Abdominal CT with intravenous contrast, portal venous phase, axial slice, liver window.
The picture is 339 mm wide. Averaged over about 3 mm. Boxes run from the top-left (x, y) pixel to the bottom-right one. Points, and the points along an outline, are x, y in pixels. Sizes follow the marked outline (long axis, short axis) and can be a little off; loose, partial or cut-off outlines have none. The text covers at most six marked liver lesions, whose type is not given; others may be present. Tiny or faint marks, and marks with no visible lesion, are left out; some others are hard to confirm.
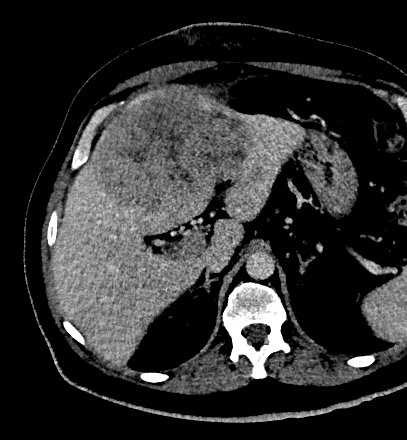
Hypoattenuating lesion in the liver, about 127 by 87 mm. It measures about 70 HU against about 95 HU in the liver around it. Its outline runs through 174,89 199,95 218,112 240,118 249,141 244,158 232,164 229,176 201,174 194,168 193,187 150,211 142,203 122,199 109,189 101,170 101,147 111,128 128,112 152,99 171,95.